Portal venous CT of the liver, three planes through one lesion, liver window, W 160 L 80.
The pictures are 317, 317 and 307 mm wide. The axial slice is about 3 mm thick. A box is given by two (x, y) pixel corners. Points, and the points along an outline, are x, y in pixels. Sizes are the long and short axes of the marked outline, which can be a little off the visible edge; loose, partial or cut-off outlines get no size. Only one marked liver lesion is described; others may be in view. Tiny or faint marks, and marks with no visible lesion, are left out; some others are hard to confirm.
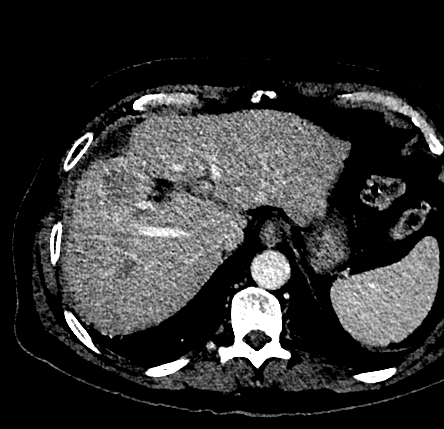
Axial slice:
This slice shows a rounded mildly hypoattenuating lesion in the right lobe, about 27 by 23 mm. It measures about 70 HU against about 85 HU in the liver around it. It lies within (103, 171)-(137, 203).
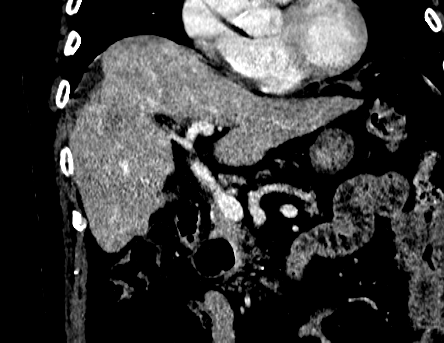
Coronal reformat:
It lies at (119, 118).
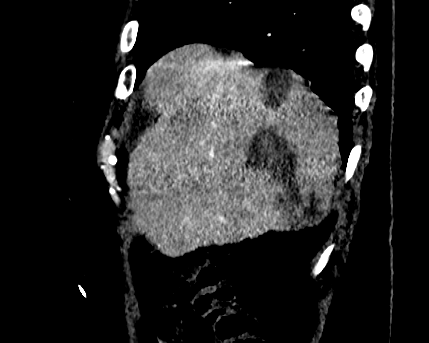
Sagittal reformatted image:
Position: (185, 122).
Conclusion: Rounded mildly hypoattenuating lesion in the right lobe.